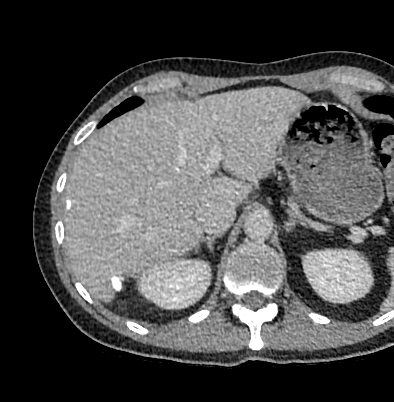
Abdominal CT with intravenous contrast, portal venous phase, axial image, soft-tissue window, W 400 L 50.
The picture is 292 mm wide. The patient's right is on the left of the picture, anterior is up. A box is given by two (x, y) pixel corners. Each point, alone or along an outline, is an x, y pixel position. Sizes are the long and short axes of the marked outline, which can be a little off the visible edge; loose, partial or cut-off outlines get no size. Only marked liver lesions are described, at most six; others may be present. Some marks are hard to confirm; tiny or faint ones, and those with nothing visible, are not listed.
There is a markedly hyperattenuating lesion in the right lobe, posteriorly, subcapsular. It is larger on the slices above. It contains markedly hyperattenuating material (over 300 HU) at (116, 283). Position: (117, 284).